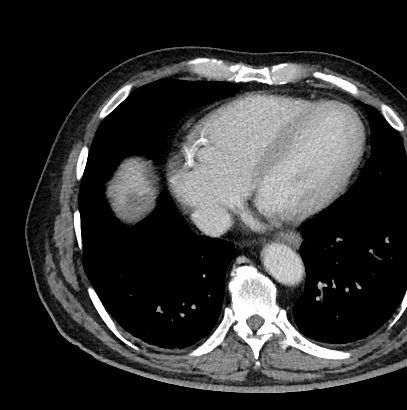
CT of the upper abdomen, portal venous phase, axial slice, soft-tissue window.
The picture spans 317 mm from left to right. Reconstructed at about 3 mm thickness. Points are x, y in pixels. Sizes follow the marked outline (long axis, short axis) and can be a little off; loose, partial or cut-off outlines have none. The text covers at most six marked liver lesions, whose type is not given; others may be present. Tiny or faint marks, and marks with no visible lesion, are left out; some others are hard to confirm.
FINDINGS: Two focal liver lesions are marked on this slice. (1) Focal lesion, in the right lobe, at (136, 205). This slice passes near its upper end. (2) Hypoattenuating focal lesion in the right liver lobe, at (147, 174). This slice passes near its upper end.
Summary: Multiple liver lesions in the right lobe.